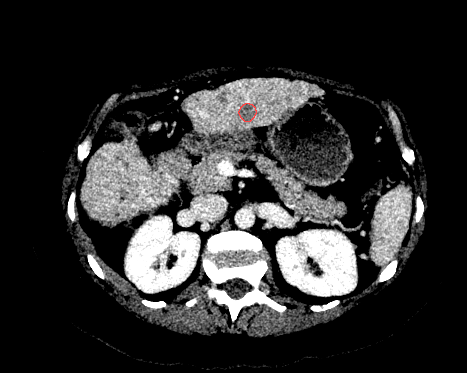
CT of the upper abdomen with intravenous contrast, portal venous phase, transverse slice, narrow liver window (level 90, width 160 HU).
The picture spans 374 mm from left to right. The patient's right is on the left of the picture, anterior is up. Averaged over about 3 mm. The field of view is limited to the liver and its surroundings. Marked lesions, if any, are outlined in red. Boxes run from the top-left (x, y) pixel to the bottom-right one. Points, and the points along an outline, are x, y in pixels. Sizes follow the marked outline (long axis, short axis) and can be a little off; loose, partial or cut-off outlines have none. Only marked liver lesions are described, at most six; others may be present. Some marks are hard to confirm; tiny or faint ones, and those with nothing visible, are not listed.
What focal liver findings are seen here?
Hypoattenuating lesion in the left hepatic lobe, about 14 by 12 mm.
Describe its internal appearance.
It measures about 80 HU against about 115 HU in the liver around it.